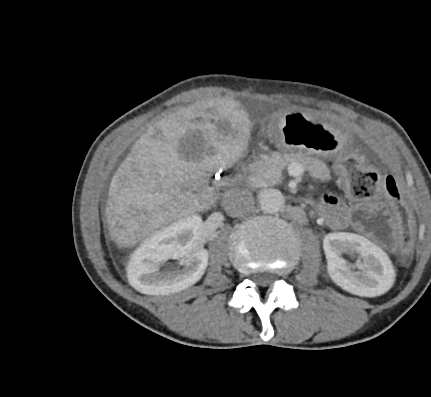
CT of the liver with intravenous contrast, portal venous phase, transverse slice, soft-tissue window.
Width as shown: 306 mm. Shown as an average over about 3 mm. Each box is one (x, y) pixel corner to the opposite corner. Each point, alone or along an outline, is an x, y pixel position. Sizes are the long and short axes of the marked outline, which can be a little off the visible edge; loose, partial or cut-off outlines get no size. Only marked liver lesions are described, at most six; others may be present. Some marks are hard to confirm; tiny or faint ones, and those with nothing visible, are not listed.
FINDINGS: This slice shows a lobulated hypoattenuating, poorly enhancing lesion in the liver. This slice passes near its lower end. It measures about 50 HU against about 90 HU in the liver around it. Its outline is notched, as when neighboring lesions touch. Position: (196, 145).
Conclusion: Lobulated hypoattenuating, poorly enhancing lesion in the liver on this slice.